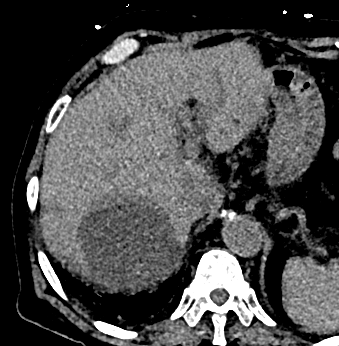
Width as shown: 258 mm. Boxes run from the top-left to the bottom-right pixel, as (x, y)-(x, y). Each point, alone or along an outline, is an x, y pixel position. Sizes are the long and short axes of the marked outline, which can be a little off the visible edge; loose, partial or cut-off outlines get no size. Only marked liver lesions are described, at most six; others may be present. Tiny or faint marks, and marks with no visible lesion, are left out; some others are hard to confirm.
Liver CT, transverse slice, liver window.
This slice shows at least two marked liver lesions. (1) 7.9 x 7.3 cm round lesion in the right hepatic lobe, within (77, 195)-(177, 289). (2) 1.8 x 1.2 cm ovoid lesion in the liver, within (109, 117)-(131, 134).